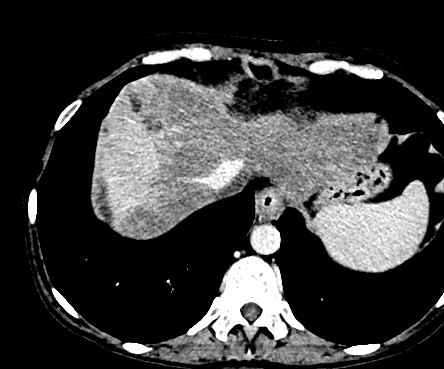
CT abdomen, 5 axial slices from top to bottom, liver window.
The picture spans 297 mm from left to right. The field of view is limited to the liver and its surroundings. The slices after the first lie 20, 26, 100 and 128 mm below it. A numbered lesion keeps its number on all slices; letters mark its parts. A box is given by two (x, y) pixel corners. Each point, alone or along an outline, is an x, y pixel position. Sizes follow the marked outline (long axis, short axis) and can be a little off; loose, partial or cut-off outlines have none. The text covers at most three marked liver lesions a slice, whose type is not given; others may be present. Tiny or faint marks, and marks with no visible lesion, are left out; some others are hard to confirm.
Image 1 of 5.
This slice shows two marked liver lesions. (1) Hypoattenuating mass lesion, in the liver, at (159, 100). (2) Hypoattenuating lesion in the right lobe, at (143, 217). Lesion 1 is hypoattenuating to the liver parenchyma by about 20 HU (45 versus 65 HU).
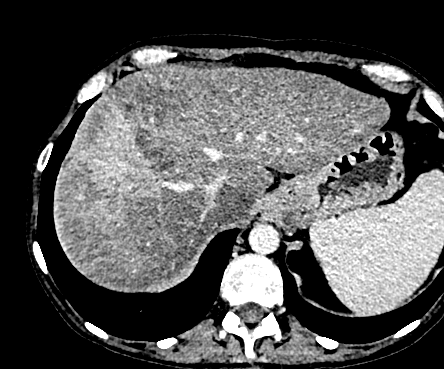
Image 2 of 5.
There are at least three marked areas on this slice; they are parts of at least two liver lesions. (1a) Large hypoattenuating part, in the liver, at (148, 104). (3) Oval hypoattenuating lesion, in the liver, at (235, 202). It is larger on the slices below. (1b) Hypoattenuating part in the right liver lobe, toward the front, at (95, 122). Part 1a is hypoattenuating to the liver parenchyma by about 20 HU (40 versus 60 HU). It may consist of adjoining lesions.
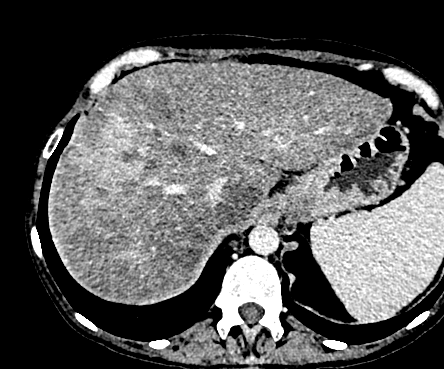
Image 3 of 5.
At least four marked liver lesions are seen on this slice. (1) Large mildly hypoattenuating mass, in the liver, at (141, 103). (3) Hypoattenuating lesion in the liver, at (239, 198). It is larger on the slices below. (4) Hypoattenuating lesion in the liver, at (188, 258). Lesion 1's attenuation is about 45 HU; the adjacent liver is about 60 HU. It could be a cluster of lesions or two adjacent lesions that have merged.
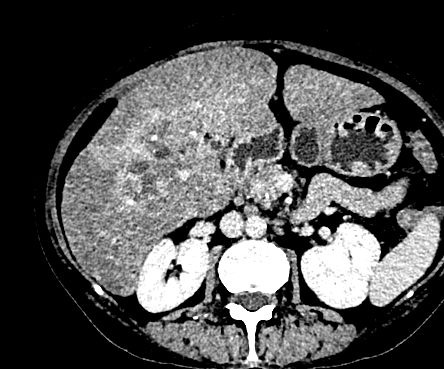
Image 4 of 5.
One marked liver lesion appears as at least three separate parts on this slice. (3a) Large heterogeneous part, mainly in the right lobe, at (91, 186). (3b) Hypoattenuating part mostly in the right hepatic lobe, at (119, 127). (3c) Hypoattenuating part in the liver, at (183, 150). Part 3a's outline is notched, as when neighboring lesions touch.
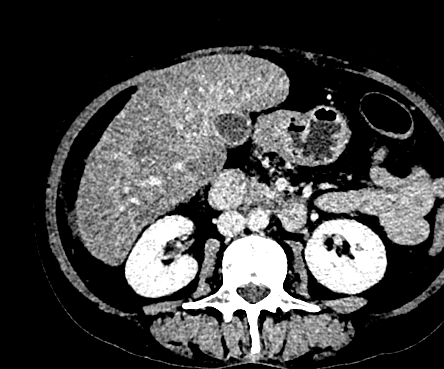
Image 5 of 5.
(5) A faintly hypoattenuating lesion is seen in the liver. Its attenuation is about 40 HU; the adjacent liver is about 55 HU. Position: (206, 164).
Summary: Six marked liver lesions are seen on these slices in both lobes.